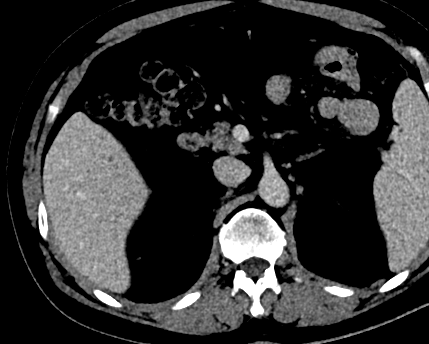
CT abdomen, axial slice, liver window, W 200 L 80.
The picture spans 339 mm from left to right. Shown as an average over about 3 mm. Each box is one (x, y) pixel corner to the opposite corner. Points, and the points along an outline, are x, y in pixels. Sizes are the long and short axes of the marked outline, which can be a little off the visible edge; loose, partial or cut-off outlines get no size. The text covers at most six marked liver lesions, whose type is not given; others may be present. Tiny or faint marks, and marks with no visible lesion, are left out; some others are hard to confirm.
Description: This slice shows a hypoattenuating focal lesion in the right liver lobe, about 5 mm. It is too small to characterize. It lies within (108, 156) to (113, 161).
Summary: Hypoattenuating focal lesion in the right liver lobe, up to 5 mm here.